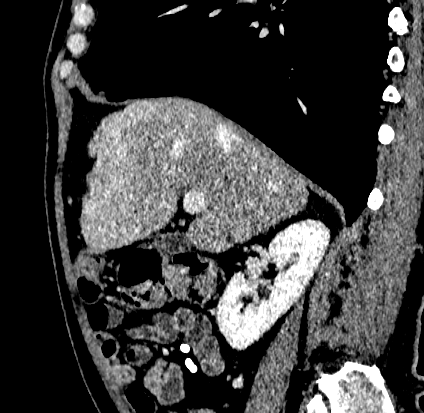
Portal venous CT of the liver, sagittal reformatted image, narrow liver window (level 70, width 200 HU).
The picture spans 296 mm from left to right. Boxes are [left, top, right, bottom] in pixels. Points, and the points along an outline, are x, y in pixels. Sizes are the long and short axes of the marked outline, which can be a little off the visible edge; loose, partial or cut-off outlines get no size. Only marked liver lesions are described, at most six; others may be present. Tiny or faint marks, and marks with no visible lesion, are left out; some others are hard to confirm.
On this image: This plane shows a rounded slightly hypoattenuating mass lesion in the liver, about 3.3 x 2.9 cm. Its attenuation is about 80 HU; the adjacent liver is about 95 HU. Its outline runs through 153,115 162,115 168,120 173,128 172,137 169,145 156,157 144,158 133,150 132,142 128,137 128,132 139,120 150,118.
IMPRESSION: Rounded slightly hypoattenuating mass lesion in the liver, up to 3.3 cm here.